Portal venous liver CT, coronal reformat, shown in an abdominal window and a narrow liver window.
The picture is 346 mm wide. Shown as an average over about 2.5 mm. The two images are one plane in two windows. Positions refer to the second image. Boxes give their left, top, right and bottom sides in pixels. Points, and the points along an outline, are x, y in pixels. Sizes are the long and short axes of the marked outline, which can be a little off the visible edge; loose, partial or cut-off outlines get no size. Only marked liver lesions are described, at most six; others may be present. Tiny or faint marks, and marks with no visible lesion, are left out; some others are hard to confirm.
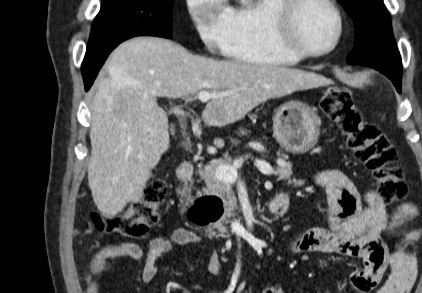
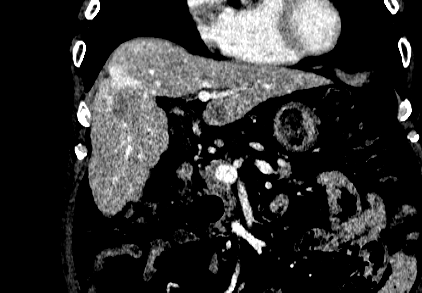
There is a hypoattenuating lesion in the liver, measuring about 2.7 x 2.5 cm. It is hypoattenuating to the liver parenchyma by about 20 HU (95 versus 115 HU). Its outline runs through (123, 88) (129, 88) (135, 90) (140, 96) (139, 112) (133, 118) (118, 117) (114, 114) (112, 110) (114, 96) (118, 90).